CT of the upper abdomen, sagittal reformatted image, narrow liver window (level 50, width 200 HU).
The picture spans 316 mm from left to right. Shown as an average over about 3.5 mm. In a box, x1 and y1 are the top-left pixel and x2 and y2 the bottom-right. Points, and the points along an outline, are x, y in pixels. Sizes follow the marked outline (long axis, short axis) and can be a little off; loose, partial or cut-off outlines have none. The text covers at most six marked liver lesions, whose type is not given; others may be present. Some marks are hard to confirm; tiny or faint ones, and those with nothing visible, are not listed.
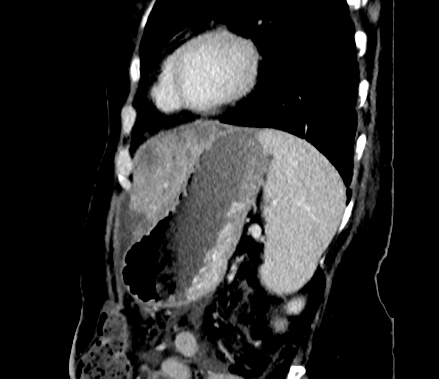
- Findings: This plane shows a hypoattenuating focal lesion in the left lobe, about 18 x 16 mm.
- Appearance: Its attenuation is about 30 HU; the adjacent liver is about 60 HU.
- Position: Its outline runs through 132,211 142,212 150,222 149,227 145,231 134,232 129,228 128,216.
- Impression: Hypoattenuating focal lesion in the left lobe, up to 1.8 cm here.